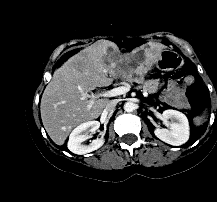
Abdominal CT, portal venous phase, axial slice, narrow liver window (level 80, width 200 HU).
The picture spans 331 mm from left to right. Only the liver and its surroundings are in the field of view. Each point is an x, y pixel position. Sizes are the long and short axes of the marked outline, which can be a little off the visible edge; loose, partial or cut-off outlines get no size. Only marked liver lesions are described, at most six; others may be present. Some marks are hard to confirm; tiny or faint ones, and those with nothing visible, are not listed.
A lobulated hypoattenuating lesion is seen mostly in the left hepatic lobe; it measures about 6.7 x 4.8 cm overall on this slice. It is hypoattenuating to the liver parenchyma by about 25 HU (65 versus 90 HU). Its outline is notched, as when neighboring lesions touch.